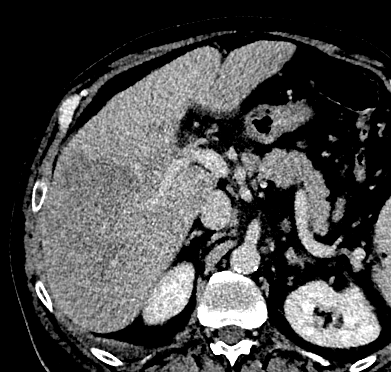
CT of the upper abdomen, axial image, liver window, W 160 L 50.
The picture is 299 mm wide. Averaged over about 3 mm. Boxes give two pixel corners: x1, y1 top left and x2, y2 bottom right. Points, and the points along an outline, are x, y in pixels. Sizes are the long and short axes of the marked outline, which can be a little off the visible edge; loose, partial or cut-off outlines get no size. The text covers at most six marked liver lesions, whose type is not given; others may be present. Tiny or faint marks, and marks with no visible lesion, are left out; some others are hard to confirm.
Description: Two focal liver lesions are marked on this slice. (1) 57 x 31 mm mildly hypoattenuating mass lesion mostly in the right hepatic lobe, outline 79,152 82,153 89,161 107,161 116,165 129,168 136,178 135,187 132,190 125,192 113,203 109,203 104,200 83,199 72,188 66,185 63,177 63,170 72,162 73,156. (2) Hypoattenuating focal lesion in the liver, at (159, 128). This slice passes near its lower end. Lesion 1 is hypoattenuating to the liver parenchyma by about 15 HU (45 versus 60 HU).
Conclusion: Multiple liver lesions, up to 5.7 cm here.